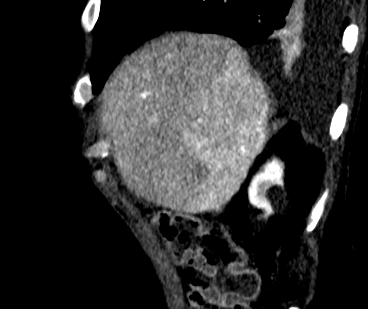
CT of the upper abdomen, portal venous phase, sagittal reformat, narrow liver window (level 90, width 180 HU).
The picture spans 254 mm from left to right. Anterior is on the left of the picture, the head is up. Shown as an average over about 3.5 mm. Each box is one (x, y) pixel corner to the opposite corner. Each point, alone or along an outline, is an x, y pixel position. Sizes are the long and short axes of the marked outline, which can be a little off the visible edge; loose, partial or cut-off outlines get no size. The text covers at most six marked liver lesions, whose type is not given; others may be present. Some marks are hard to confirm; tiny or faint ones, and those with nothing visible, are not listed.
Findings: There is a large mildly hypoattenuating lesion in the right liver lobe. It is hypoattenuating to the liver parenchyma by about 10 HU (90 versus 100 HU). It lies at (161, 169).
Impression: Large mildly hypoattenuating lesion in the right liver lobe on this plane.